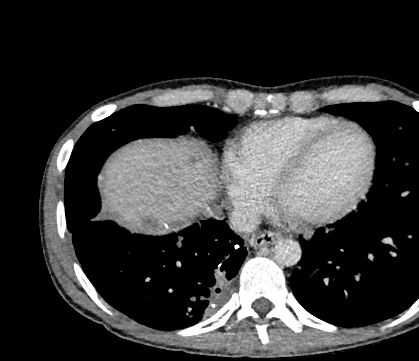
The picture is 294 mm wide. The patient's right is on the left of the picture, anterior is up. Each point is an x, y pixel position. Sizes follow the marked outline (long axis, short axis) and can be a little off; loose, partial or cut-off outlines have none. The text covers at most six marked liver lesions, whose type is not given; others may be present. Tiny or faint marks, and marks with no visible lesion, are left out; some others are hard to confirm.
Abdominal CT, portal venous phase, axial image, soft-tissue window.
This slice shows two marked areas that join into one lesion outside it. (1a) Hypoattenuating, poorly enhancing part in the right liver lobe, toward the back, at (147, 223). This slice passes near its upper end. (1b) Ovoid hypoattenuating part in the liver, at (194, 158). This slice passes near its upper end. Part 1a measures about 50 HU against about 100 HU in the liver around it.